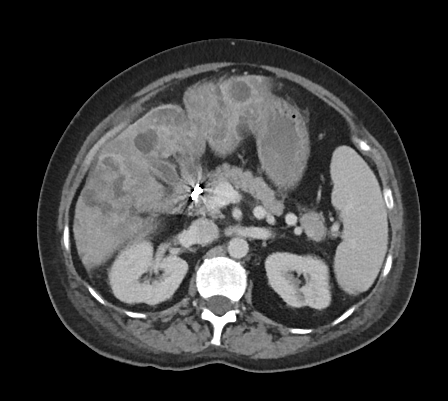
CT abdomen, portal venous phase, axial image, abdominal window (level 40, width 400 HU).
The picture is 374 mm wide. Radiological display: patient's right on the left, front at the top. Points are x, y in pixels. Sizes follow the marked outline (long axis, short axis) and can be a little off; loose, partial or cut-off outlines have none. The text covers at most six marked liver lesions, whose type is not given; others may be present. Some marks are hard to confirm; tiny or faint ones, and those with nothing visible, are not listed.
This slice shows at least seven marked areas, which belong to at least two liver lesions. (1) Lobulated hypoattenuating mass lesion, in the right hepatic lobe, subcapsular, at (107, 193). (2a) Hypoattenuating part, in the left lobe, at (278, 126). (2b) Poorly enhancing, hypoattenuating part, 32 by 17 mm, mainly in the left lobe, subcapsular, at (167, 115). (2c) Lobulated hypoattenuating part in the left lobe, at (216, 131). (2d) Hypoattenuating part, 22 by 20 mm, in the liver, at (146, 142). (2e) 20 by 18 mm round hypoattenuating part in the left hepatic lobe, at (239, 91). Lesion 1's attenuation is about 45 HU; the adjacent liver is about 65 HU. It may consist of adjoining lesions.